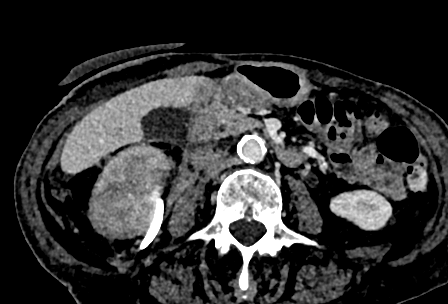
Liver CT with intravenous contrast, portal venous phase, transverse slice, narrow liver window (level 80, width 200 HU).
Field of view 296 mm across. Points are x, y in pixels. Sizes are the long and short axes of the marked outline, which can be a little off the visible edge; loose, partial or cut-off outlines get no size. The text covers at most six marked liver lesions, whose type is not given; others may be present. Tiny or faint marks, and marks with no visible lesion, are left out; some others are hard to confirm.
Description: Hypoattenuating lesion in the liver. Its attenuation is about 65 HU; the adjacent liver is about 90 HU. It lies at (201, 91).
Conclusion: Hypoattenuating lesion in the liver.